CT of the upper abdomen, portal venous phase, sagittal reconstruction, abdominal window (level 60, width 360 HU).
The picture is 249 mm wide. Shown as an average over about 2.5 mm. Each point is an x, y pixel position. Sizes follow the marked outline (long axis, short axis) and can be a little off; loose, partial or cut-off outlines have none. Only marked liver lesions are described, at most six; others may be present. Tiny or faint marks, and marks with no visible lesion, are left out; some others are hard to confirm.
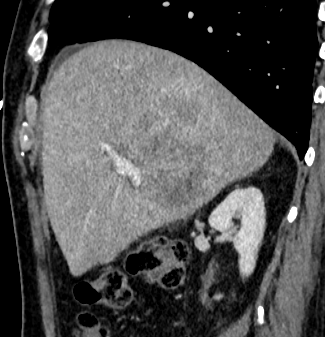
Two marked liver lesions are seen on this plane. (1) Hypoattenuating mass lesion, 8.3 x 5.2 cm, mainly in the right lobe, at (176, 169). (2) 2.8 x 2.0 cm hypoattenuating lesion in the right liver lobe, at (183, 110). Lesion 1's attenuation is about 65 HU; the adjacent liver is about 95 HU. It is partially enhancing, ranging from about 35 to 95 HU.